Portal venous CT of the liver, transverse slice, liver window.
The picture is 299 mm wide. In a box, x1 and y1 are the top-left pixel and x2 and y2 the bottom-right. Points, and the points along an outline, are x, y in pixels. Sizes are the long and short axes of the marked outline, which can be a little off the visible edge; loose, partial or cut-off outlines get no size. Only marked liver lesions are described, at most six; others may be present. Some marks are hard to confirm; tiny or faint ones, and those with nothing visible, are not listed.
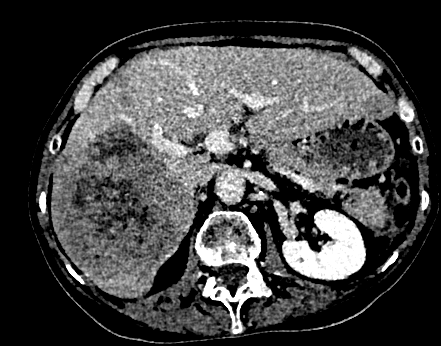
FINDINGS: This slice shows a hypoattenuating mass lesion mainly in the right lobe, about 10.5 x 8.3 cm. Its attenuation is about 60 HU; the adjacent liver is about 90 HU. It is partially enhancing, ranging from about 25 to 80 HU. Location on the image: x1=60 y1=123 x2=184 y2=276.
IMPRESSION: Hypoattenuating mass lesion, 10.5 cm, mainly in the right lobe.